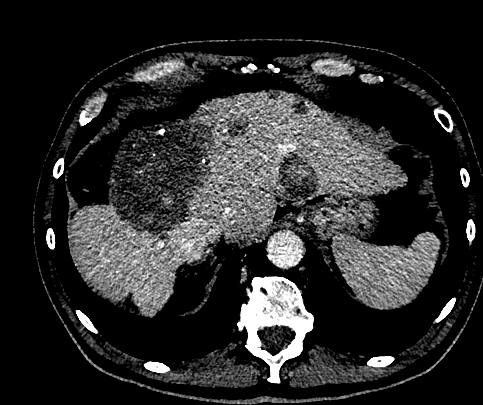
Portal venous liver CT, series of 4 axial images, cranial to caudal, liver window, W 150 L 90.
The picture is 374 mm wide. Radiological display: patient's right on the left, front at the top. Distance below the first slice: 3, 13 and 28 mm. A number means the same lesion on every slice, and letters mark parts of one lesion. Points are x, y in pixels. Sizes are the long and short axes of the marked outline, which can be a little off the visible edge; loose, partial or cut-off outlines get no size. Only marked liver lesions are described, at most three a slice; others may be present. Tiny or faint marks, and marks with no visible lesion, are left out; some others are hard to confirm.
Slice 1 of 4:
At least five marked liver lesions are seen on this slice. (1) 94 x 68 mm ovoid hypoattenuating lesion mostly in the right hepatic lobe, subcapsular, at (150, 187). (2) Hypoattenuating lesion, 36 x 28 mm, in the left hepatic lobe, at (299, 180). (3) Poorly enhancing, hypoattenuating lesion, 18 x 14 mm, in the left lobe, at (238, 127). Lesion 1 is hypoattenuating to the liver parenchyma by about 55 HU (40 versus 95 HU). A markedly hyperattenuating focus of over 500 HU lies within it.
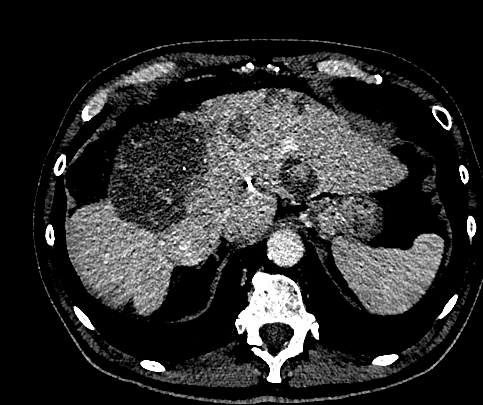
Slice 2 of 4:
This slice shows at least five marked liver lesions. (1) Hypoattenuating, poorly enhancing lesion, 94 x 66 mm, mainly in the right lobe, subcapsular, at (160, 165). (2) 35 x 28 mm hypoattenuating mass lesion in the left hepatic lobe, at (299, 179). (3) 19 x 15 mm poorly enhancing, hypoattenuating lesion in the left liver lobe, at (239, 127). Lesion 1 measures about 40 HU against about 90 HU in the liver around it.
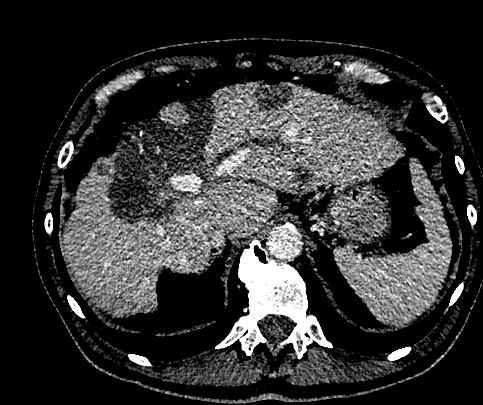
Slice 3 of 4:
Three focal liver lesions are marked on this slice. (1) Lobulated hypoattenuating, poorly enhancing lesion mostly in the right hepatic lobe, 112 x 68 mm overall, at (138, 189). (4) 29 x 22 mm ovoid poorly enhancing, hypoattenuating focal lesion in the left hepatic lobe, subcapsular, at (269, 95). (2) Rounded poorly enhancing, hypoattenuating focal lesion in the left hepatic lobe, at (302, 176). This slice passes near its lower end. Lesion 1's attenuation is about 40 HU; the adjacent liver is about 90 HU. It may consist of adjoining lesions.
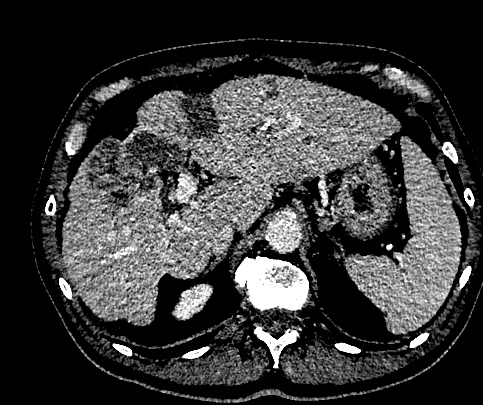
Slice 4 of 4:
This slice shows three marked areas, which belong to two liver lesions. (1a) Hypoattenuating part in the right liver lobe, subcapsular, 78 x 57 mm overall, at (120, 170). (1b) Poorly enhancing, hypoattenuating part, 36 x 26 mm, in the liver, at (202, 113). (4) Hypoattenuating, poorly enhancing lesion in the left lobe, at (272, 93). This slice passes near its lower end. Part 1a is hypoattenuating to the liver parenchyma by about 40 HU (55 versus 95 HU). It enhances only in part, measuring from about 20 to 90 HU.
Summary: Five marked liver lesions are seen on these slices in both lobes. The largest has a longest axial diameter of 112 mm over all slices, spans 118 mm from top to bottom and holds about 330 mL.